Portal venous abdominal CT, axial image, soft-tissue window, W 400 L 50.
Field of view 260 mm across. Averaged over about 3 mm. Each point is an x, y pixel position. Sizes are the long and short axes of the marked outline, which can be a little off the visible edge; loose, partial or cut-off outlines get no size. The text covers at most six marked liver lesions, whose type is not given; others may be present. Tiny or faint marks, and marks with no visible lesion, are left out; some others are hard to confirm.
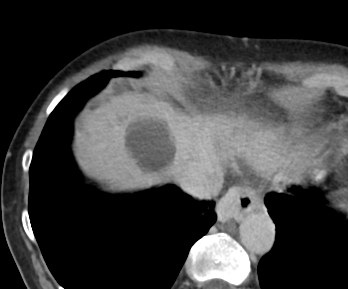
FINDINGS: A hypoattenuating focal lesion is seen in the liver; it measures about 4.4 x 3.6 cm on this slice. It measures about 10 HU against about 95 HU in the liver around it.
Conclusion: Hypoattenuating focal lesion, 4.4 cm, in the liver.